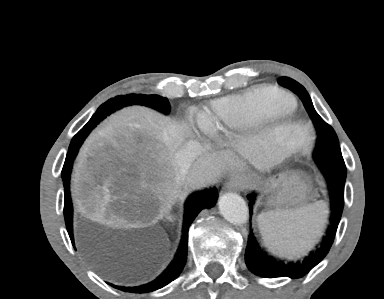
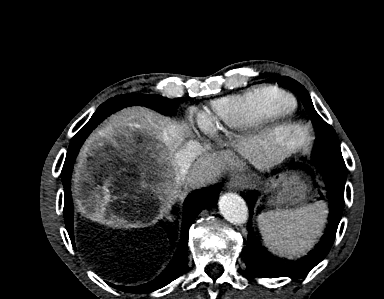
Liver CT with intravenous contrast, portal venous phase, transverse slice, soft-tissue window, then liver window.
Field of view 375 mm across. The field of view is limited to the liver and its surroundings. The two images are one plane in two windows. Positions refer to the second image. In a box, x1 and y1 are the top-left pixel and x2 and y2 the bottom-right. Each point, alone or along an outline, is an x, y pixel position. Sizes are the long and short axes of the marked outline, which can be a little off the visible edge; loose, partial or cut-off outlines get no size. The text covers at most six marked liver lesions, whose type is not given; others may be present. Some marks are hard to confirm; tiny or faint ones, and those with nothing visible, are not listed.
- Findings: Hypoattenuating mass mostly in the right hepatic lobe, about 10.1 x 9.3 cm.
- Appearance: It is hypoattenuating to the liver parenchyma by about 45 HU (50 versus 95 HU). It enhances only in part, measuring from about 25 to 85 HU.
- Position: x1=78 y1=126 x2=175 y2=223.
- Impression: Hypoattenuating mass mostly in the right hepatic lobe, up to 10.1 cm here.